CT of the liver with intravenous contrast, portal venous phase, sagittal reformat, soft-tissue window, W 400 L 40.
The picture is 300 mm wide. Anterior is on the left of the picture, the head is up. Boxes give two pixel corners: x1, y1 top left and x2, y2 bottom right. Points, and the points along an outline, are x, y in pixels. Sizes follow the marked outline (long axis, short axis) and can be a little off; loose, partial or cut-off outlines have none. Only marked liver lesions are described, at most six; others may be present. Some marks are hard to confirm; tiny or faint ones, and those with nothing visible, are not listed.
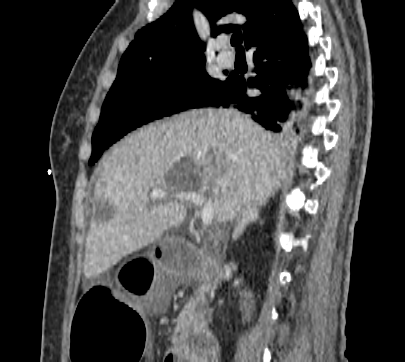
Description: Two marked liver lesions are seen on this plane. (1) 4.9 x 2.8 cm hypoattenuating lesion in the liver, within x1=165 y1=149 x2=228 y2=191. (2) Round hypoattenuating lesion, 2.0 x 1.8 cm, in the left liver lobe, within x1=92 y1=197 x2=115 y2=223. Lesion 1 measures about 30 HU against about 95 HU in the liver around it. It enhances only in part, measuring from about 0 to 85 HU. It is well circumscribed.
Impression: Multiple liver lesions, up to 4.9 cm here.